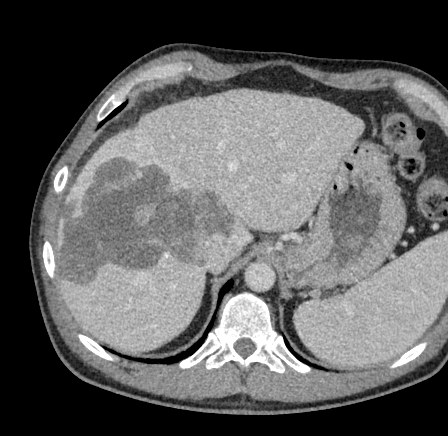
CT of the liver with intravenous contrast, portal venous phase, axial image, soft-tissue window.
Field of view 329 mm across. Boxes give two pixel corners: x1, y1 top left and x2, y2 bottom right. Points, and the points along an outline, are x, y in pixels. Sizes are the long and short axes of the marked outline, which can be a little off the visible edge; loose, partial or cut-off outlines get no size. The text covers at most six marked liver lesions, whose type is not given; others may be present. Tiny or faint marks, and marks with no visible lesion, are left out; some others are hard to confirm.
On this image: This slice shows a hypoattenuating lesion mainly in the right lobe, about 134 by 85 mm overall. It measures about 40 HU against about 120 HU in the liver around it. It is partially enhancing, ranging from about 15 to 85 HU. It could be a cluster of lesions or two adjacent lesions that have merged. Its margin is well defined. Its bounding box is x1=58 y1=158 x2=233 y2=284.
Impression: Hypoattenuating lesion, 13.4 cm, mainly in the right lobe.